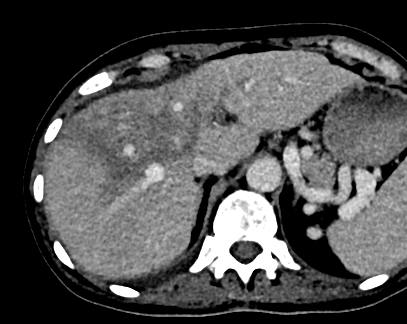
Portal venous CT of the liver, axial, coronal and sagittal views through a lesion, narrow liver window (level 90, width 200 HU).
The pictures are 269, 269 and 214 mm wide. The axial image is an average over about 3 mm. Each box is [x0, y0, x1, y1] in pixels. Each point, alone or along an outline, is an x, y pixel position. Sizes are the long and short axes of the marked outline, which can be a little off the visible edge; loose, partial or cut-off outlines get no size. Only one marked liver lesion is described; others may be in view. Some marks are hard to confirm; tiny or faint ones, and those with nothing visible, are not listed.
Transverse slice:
This slice shows a hypoattenuating lesion mostly in the right hepatic lobe, about 97 by 62 mm. It measures about 75 HU against about 95 HU in the liver around it. Its outline runs through 169,85 175,86 185,96 203,94 206,100 205,118 198,132 193,153 169,164 153,163 144,170 139,179 119,193 108,194 105,190 105,169 98,161 68,143 64,136 68,124 92,104 112,95 129,91 155,93.
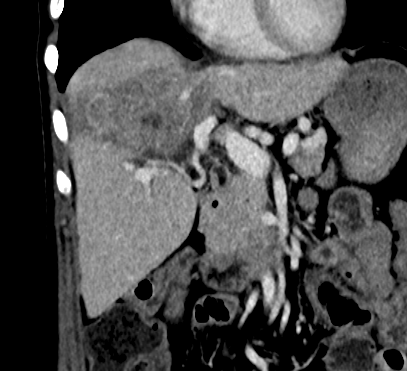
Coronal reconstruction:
96 by 58 mm. Its outline runs through 150,67 184,71 192,80 205,79 213,85 214,93 209,107 191,124 182,146 173,152 148,154 143,150 117,146 109,141 93,140 77,131 71,114 71,103 77,95 120,82.
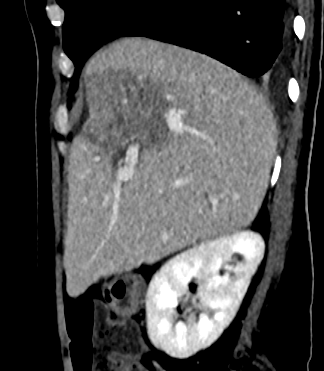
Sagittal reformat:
66 by 59 mm. Outline: 107,68 129,68 161,83 164,94 170,103 165,115 168,127 168,138 165,143 154,147 143,147 138,143 130,143 126,145 120,154 111,154 83,137 83,130 93,117 87,93 88,79.
Summary: The lesion has a longest axial diameter of 100 mm over all slices, spans 59 mm from top to bottom and holds about 150 mL.